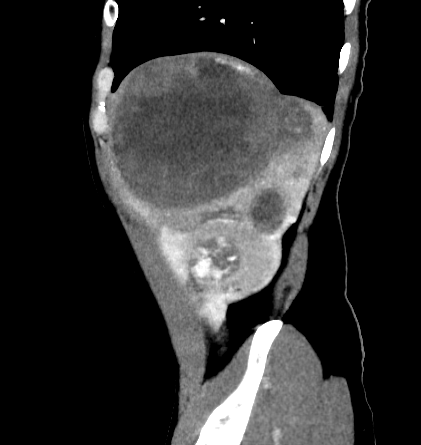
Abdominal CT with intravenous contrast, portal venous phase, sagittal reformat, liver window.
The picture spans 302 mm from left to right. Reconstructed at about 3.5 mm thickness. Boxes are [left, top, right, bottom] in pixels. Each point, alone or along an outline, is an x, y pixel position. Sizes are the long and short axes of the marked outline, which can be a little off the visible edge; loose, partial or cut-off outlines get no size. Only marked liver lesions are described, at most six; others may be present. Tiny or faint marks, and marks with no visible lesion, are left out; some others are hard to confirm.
On this image: This plane shows at least three marked liver lesions. (1) Large poorly enhancing, hypoattenuating mass, in the right liver lobe, abutting the liver capsule, at (196, 129). (2) Mass, in the right lobe, at (215, 262). (3) Poorly enhancing, hypoattenuating mass lesion, 34 x 27 mm, in the right liver lobe, outline 268,187 274,187 277,189 285,196 287,201 287,213 285,220 279,229 271,233 260,231 251,220 249,214 250,206 255,197 261,190 267,189. Lesion 1's attenuation is about 40 HU; the adjacent liver is about 85 HU.
Conclusion: Multiple liver lesions in the right lobe.